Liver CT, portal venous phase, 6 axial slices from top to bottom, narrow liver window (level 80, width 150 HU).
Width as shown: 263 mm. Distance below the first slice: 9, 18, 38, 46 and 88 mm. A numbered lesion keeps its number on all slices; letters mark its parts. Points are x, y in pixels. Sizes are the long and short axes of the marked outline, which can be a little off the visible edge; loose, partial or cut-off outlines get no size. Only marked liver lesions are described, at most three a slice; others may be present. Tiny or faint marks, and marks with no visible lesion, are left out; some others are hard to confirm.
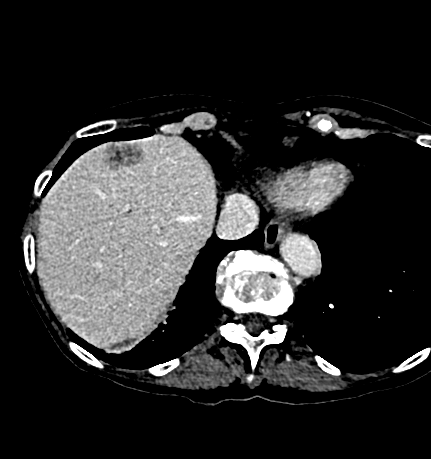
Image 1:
(1) This slice shows an oval hypoattenuating lesion in the right liver lobe, subcapsular, about 23 x 14 mm. Its attenuation is about 65 HU; the adjacent liver is about 110 HU.
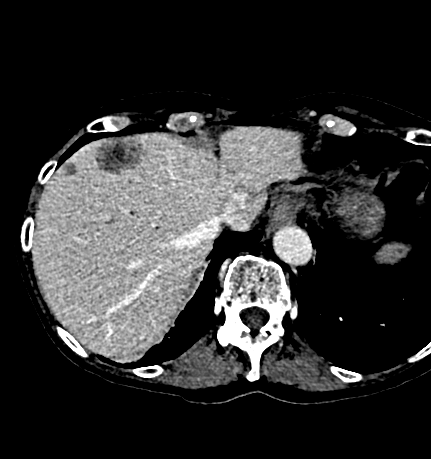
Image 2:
This slice shows at least two marked liver lesions. (1) Ovoid hypoattenuating, poorly enhancing lesion, 30 x 20 mm, in the right liver lobe, at (116, 156). (2) 7 mm hypoattenuating lesion in the right hepatic lobe, at (71, 169). At this size, lesion 2 is too small to characterize. Lesion 1 measures about 55 HU against about 105 HU in the liver around it.
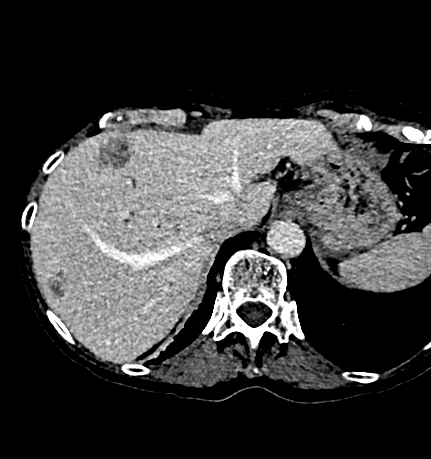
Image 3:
Two marked liver lesions are seen on this slice. (1) Hypoattenuating focal lesion, 22 x 19 mm, in the right lobe, at (116, 153). (3) Hypoattenuating, poorly enhancing focal lesion in the right lobe, at (57, 289). Lesion 1's attenuation is about 70 HU; the adjacent liver is about 105 HU.
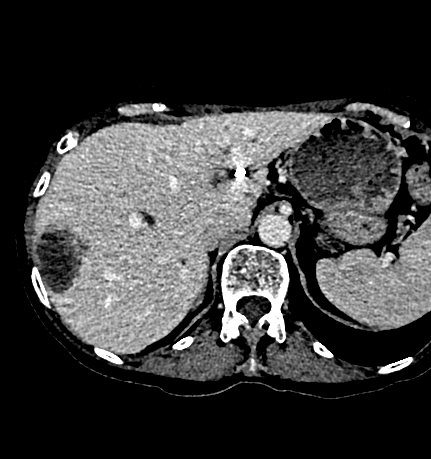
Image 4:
(4) Poorly enhancing, hypoattenuating mass in the right liver lobe, about 40 x 32 mm. It is hypoattenuating to the liver parenchyma by about 65 HU (35 versus 100 HU).
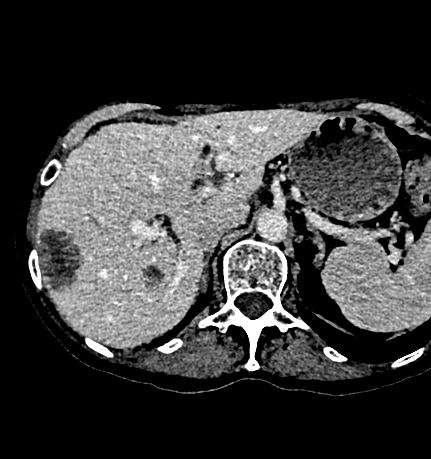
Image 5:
Two focal liver lesions are marked on this slice. (4) Oval hypoattenuating, poorly enhancing mass, 37 x 25 mm, in the right lobe, at (59, 255). (5) 14 x 12 mm hypoattenuating, poorly enhancing lesion in the right hepatic lobe, at (153, 276). Lesion 4 is hypoattenuating to the liver parenchyma by about 55 HU (45 versus 100 HU).
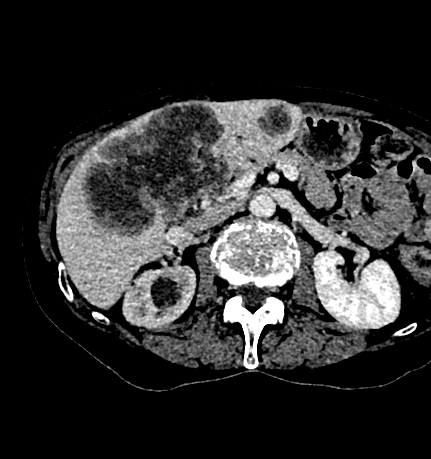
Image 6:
This slice shows at least two marked liver lesions. (6) 97 x 70 mm hypoattenuating mass lesion mostly in the right hepatic lobe, at (167, 166). (7) 21 x 20 mm round poorly enhancing, hypoattenuating lesion in the left hepatic lobe, at (276, 121). Lesion 6 is hypoattenuating to the liver parenchyma by about 65 HU (35 versus 100 HU). It enhances only in part, measuring from about 15 to 70 HU.
Conclusion: Seven marked liver lesions are seen on these slices in both lobes. The largest has a longest axial diameter of 98 mm over all slices, spans 89 mm from top to bottom and holds about 270 mL.